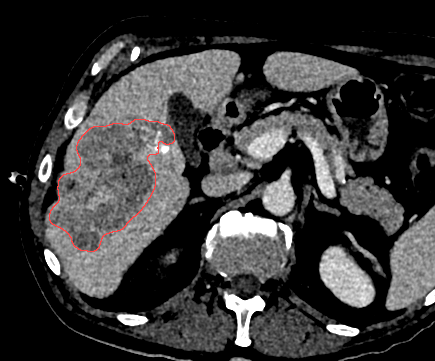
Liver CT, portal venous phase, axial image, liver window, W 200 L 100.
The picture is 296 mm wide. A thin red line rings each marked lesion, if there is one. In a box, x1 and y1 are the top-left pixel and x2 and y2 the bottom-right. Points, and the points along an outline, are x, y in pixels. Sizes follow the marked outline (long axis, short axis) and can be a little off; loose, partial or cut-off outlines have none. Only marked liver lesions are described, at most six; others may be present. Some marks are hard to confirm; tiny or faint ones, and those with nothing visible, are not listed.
Findings: There is a hypoattenuating mass in the right liver lobe, measuring about 103 by 61 mm. It is hypoattenuating to the liver parenchyma by about 30 HU (85 versus 115 HU). It enhances unevenly, from about 60 to 115 HU.
Conclusion: Hypoattenuating mass in the right liver lobe, 10.3 cm on this slice.